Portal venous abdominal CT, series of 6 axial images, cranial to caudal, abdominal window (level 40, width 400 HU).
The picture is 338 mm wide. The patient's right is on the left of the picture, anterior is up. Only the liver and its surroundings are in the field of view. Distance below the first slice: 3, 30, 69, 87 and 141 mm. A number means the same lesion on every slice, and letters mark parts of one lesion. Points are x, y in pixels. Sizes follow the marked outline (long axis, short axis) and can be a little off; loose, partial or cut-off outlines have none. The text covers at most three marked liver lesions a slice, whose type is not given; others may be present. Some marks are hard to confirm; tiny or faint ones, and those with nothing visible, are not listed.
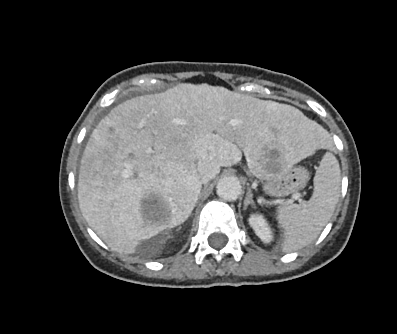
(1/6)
At least five marked liver lesions are seen on this slice. (1) Round hypoattenuating, poorly enhancing mass, 3.1 x 2.6 cm, in the right hepatic lobe, toward the back, at (155, 210). (2) Hypoattenuating lesion, 2.8 x 2.6 cm, in the liver, at (270, 159). (3) 0.8 x 0.6 cm hypoattenuating lesion in the left lobe, at (274, 131). Lesion 1 measures about 50 HU against about 120 HU in the liver around it.
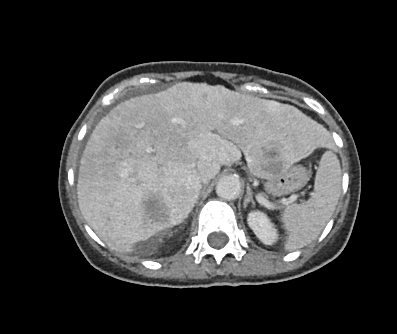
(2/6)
This slice shows three marked liver lesions. (2) 2.9 x 2.5 cm rounded hypoattenuating focal lesion in the liver, at (269, 158). (1) 2.8 x 2.1 cm ovoid poorly enhancing, hypoattenuating lesion in the right hepatic lobe, posteriorly, at (155, 209). (4) Hypoattenuating focal lesion in the right hepatic lobe, at (121, 142). It is larger on the slices below. Lesion 2's attenuation is about 70 HU; the adjacent liver is about 105 HU.
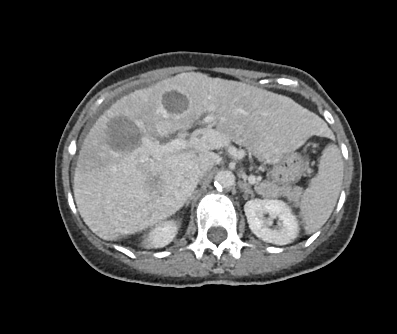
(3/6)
Three focal liver lesions are marked on this slice. (4) 3.4 x 3.1 cm round poorly enhancing, hypoattenuating lesion in the right hepatic lobe, at (122, 134). (5) 2.4 x 1.9 cm hypoattenuating lesion in the liver, at (174, 102). (6) Rounded hypoattenuating lesion, 1.7 x 1.5 cm, in the right hepatic lobe, at (154, 183). Lesion 4 is hypoattenuating to the liver parenchyma by about 60 HU (45 versus 105 HU). It is well circumscribed.
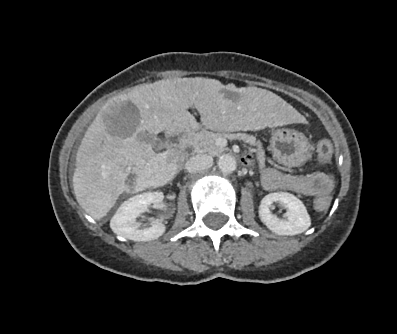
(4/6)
This slice shows four marked areas, which belong to three liver lesions. (7a) Poorly enhancing, hypoattenuating part, 3.4 x 3.3 cm, in the right liver lobe, anteriorly, at (121, 119). (8) 1.7 x 0.9 cm hypoattenuating lesion in the left liver lobe, at (230, 94). (7b) 1.1 x 1.0 cm round hypoattenuating, poorly enhancing part in the right liver lobe, at (143, 137). Part 7a measures about 45 HU against about 100 HU in the liver around it.
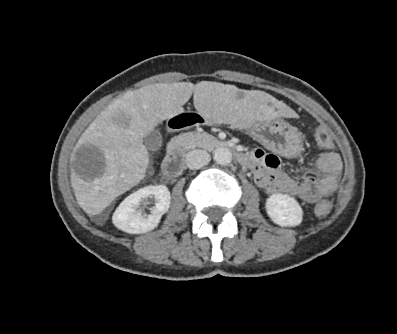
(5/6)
Three focal liver lesions are marked on this slice. (9) Rounded hypoattenuating lesion, 3.2 x 3.0 cm, in the right hepatic lobe, at (89, 163). (7) Hypoattenuating focal lesion, in the right hepatic lobe, anteriorly, at (121, 118). This slice passes near its lower end. (8) Hypoattenuating focal lesion, in the left hepatic lobe, at (239, 95). It is larger on the slices above. Lesion 9's attenuation is about 30 HU; the adjacent liver is about 105 HU. It is well circumscribed.
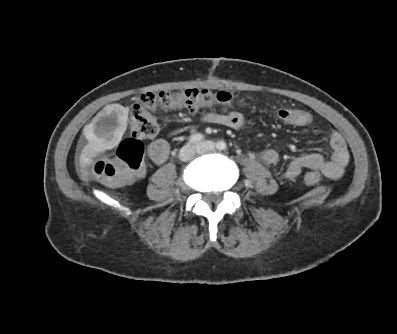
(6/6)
(10) A mass lesion is seen in the right liver lobe, anteriorly; it measures about 4.2 x 3.0 cm on this slice. It enhances only in part, measuring from about 15 to 130 HU.
Summary: More than 15 liver lesions are marked in the scan in both lobes.